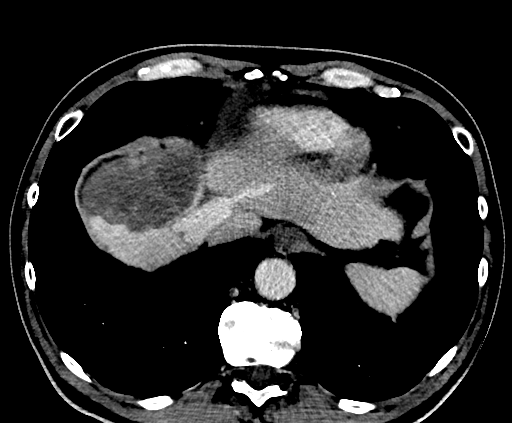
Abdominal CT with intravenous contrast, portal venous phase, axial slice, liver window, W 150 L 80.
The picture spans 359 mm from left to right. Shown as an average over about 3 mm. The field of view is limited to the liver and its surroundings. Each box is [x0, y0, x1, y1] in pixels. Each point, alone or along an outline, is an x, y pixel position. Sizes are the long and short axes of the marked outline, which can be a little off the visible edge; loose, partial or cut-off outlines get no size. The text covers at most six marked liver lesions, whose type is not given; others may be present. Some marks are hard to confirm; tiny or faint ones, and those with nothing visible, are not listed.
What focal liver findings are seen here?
Poorly enhancing, hypoattenuating mass lesion in the liver, about 84 x 55 mm.
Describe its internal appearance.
It is hypoattenuating to the liver parenchyma by about 45 HU (50 versus 95 HU).
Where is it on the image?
Position: [87, 145, 200, 229].